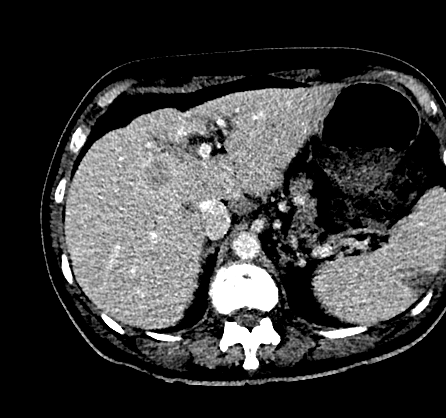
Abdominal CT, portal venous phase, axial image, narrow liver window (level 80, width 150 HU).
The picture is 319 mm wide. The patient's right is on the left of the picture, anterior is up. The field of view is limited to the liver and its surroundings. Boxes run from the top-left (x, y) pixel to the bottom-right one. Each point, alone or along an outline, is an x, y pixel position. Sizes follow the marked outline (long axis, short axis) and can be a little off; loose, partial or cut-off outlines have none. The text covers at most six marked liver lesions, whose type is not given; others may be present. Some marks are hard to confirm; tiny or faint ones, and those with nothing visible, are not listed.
Two marked liver lesions are seen on this slice. (1) 20 by 18 mm round slightly hypoattenuating lesion in the liver, outline 155,161 160,161 166,166 168,180 159,186 153,187 148,184 145,179 145,170. (2) Hypoattenuating lesion, in the liver, at (188, 208). Lesion 1's attenuation is about 90 HU; the adjacent liver is about 105 HU.